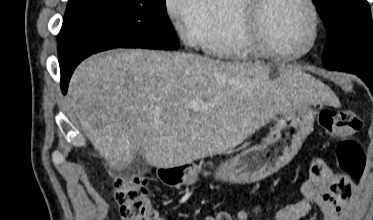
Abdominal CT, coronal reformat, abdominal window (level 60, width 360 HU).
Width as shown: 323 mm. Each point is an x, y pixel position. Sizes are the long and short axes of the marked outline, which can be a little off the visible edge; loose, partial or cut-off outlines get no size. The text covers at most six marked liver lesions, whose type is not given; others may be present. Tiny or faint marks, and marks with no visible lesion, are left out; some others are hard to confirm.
{"findings": "An ovoid hypoattenuating lesion is seen in the left liver lobe; it measures about 14 x 11 mm on this plane.", "appearance": "It measures about 10 HU against about 80 HU in the liver around it. Its margin is well defined.", "position": "(274, 72).", "impression": "Ovoid hypoattenuating lesion, 1.4 cm, in the left liver lobe."}